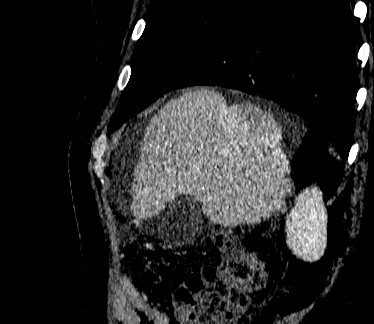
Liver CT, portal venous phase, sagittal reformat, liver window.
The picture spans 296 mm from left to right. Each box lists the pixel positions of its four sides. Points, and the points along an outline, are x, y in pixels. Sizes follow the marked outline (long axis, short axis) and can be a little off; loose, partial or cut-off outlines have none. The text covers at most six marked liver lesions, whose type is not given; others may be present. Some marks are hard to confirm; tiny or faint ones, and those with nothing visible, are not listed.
There is an oval hypoattenuating mass in the right hepatic lobe, toward the back. This plane passes near its edge. It is hypoattenuating to the liver parenchyma by about 25 HU (70 versus 95 HU). Position: (256, 121).